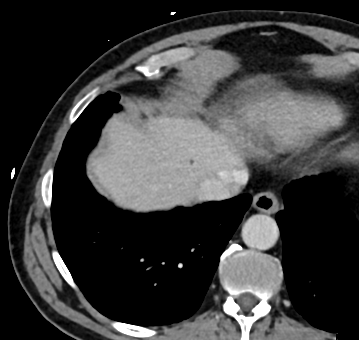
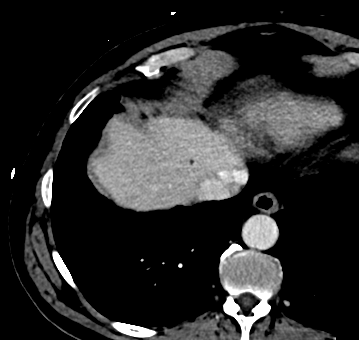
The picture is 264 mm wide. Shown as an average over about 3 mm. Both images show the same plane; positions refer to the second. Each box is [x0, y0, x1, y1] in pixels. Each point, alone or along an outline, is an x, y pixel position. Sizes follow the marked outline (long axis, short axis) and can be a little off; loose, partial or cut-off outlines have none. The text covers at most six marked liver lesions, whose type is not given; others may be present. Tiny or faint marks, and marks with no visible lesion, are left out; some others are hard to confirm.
CT of the upper abdomen, portal venous phase, axial slice, shown in an abdominal window and a narrow liver window.
Findings: There is a hypoattenuating lesion in the liver, measuring about 4 mm. It is too small to characterize. It lies within [190, 159, 193, 163].
Conclusion: Hypoattenuating lesion in the liver, 4 mm on this slice.